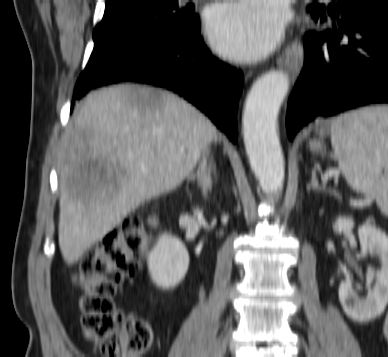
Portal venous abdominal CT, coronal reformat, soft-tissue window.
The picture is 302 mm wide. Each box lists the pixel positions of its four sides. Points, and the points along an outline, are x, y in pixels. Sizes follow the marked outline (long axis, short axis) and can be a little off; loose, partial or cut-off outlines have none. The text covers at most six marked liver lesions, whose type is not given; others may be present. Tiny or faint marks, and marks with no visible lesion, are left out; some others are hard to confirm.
FINDINGS: This plane shows two marked liver lesions. (1) 67 by 53 mm hypoattenuating, poorly enhancing mass lesion in the right liver lobe, outline (81, 122) (90, 122) (103, 147) (116, 148) (128, 167) (129, 179) (126, 180) (119, 195) (116, 195) (112, 202) (85, 205) (84, 202) (76, 202) (75, 198) (66, 195) (63, 189) (63, 138) (72, 125) (80, 125). (2) Poorly enhancing, hypoattenuating lesion, 31 by 26 mm, in the right lobe, outline (132, 84) (144, 84) (145, 87) (155, 87) (156, 90) (163, 90) (164, 102) (161, 108) (157, 108) (156, 112) (153, 112) (152, 115) (138, 115) (138, 113) (135, 112) (134, 108) (128, 108) (128, 106) (126, 105) (126, 96). Lesion 1's attenuation is about 55 HU; the adjacent liver is about 90 HU.
Impression: Multiple liver lesions in the right lobe, up to 6.7 cm here.